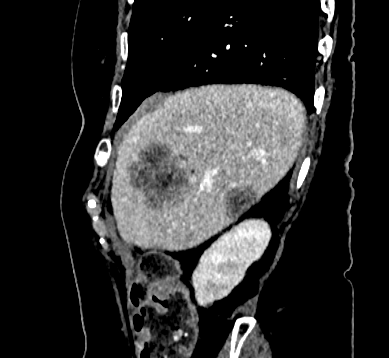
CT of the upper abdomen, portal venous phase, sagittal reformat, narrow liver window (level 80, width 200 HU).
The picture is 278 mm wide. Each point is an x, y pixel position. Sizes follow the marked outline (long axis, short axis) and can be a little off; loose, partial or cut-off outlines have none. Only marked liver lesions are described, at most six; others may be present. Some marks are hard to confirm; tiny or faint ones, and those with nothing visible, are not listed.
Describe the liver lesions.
This plane shows two marked liver lesions. (1) Hypoattenuating mass, 4.9 x 3.9 cm, in the right lobe, at (162, 181). (2) Hypoattenuating, poorly enhancing focal lesion, 2.7 x 2.0 cm, in the right hepatic lobe, abutting the liver capsule, at (239, 200).
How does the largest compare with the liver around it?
Lesion 1 measures about 60 HU against about 110 HU in the liver around it. It is partially enhancing, ranging from about 30 to 90 HU.